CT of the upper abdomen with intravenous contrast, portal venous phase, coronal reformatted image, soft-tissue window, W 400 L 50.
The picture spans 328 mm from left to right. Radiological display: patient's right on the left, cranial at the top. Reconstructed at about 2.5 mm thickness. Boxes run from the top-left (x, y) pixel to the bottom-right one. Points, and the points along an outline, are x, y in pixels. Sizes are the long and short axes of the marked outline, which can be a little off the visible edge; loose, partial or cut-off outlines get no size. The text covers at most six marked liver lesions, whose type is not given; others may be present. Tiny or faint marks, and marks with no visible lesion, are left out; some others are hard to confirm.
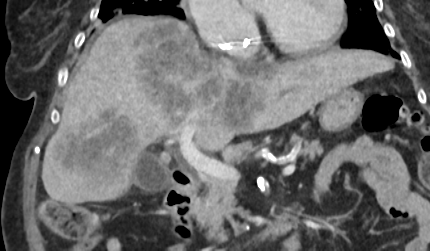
{"findings": "One marked liver lesion appears as two separate parts on this plane. (1a) Lobulated hypoattenuating part, 11.2 x 6.3 cm overall, in the liver, within (135, 21) to (275, 130). (1b) Hypoattenuating part, 6.6 x 5.0 cm, in the right liver lobe, within (55, 109) to (138, 184).", "appearance": "Part 1a is hypoattenuating to the liver parenchyma by about 50 HU (65 versus 115 HU). It enhances only in part, measuring from about 35 to 105 HU. It may consist of adjoining lesions."}